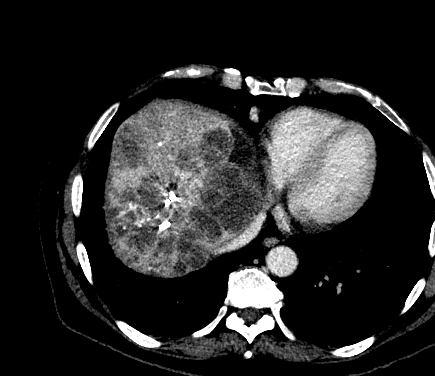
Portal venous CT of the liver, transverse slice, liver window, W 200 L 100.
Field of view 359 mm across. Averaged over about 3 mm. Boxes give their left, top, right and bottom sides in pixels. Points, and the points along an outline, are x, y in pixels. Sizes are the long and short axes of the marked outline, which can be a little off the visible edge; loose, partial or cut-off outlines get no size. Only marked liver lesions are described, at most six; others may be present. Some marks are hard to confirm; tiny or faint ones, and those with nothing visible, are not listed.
FINDINGS: One marked liver lesion appears as two separate parts on this slice. (1a) Hypoattenuating part, 13.9 x 9.1 cm, in the liver, abutting the liver capsule, within left=105, top=129, right=260, bottom=275. (1b) 3.7 x 2.9 cm hypoattenuating part mostly in the right hepatic lobe, abutting the liver capsule, outline (126, 123) (135, 124) (146, 136) (146, 153) (144, 160) (136, 166) (132, 167) (119, 166) (113, 160) (113, 146) (115, 136) (118, 130). Part 1a's attenuation is about 70 HU; the adjacent liver is about 115 HU. Its attenuation is heterogeneous, from about 35 to 130 HU. A markedly hyperattenuating focus of over 1000 HU lies within it at (172, 197).